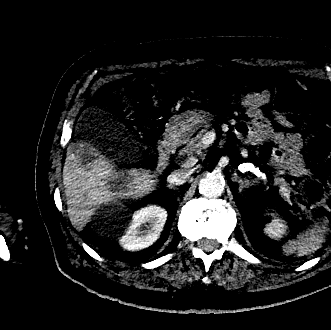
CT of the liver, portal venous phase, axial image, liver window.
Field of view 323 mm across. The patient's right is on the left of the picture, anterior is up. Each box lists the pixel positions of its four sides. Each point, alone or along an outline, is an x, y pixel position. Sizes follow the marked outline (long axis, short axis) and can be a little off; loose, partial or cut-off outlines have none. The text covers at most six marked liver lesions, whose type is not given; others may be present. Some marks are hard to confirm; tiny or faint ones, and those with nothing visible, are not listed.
Findings: Two focal liver lesions are marked on this slice. (1) Round poorly enhancing, hypoattenuating lesion, 23 by 21 mm, in the right lobe, outline (115, 174) (124, 175) (127, 178) (128, 189) (125, 192) (116, 194) (111, 192) (108, 189) (106, 184) (107, 179) (108, 177). (2) 23 by 19 mm poorly enhancing, hypoattenuating lesion in the right lobe, outline (83, 146) (89, 147) (95, 155) (95, 159) (90, 164) (88, 168) (80, 166) (77, 162) (78, 149). Lesion 1 is hypoattenuating to the liver parenchyma by about 40 HU (35 versus 75 HU).
Impression: Two liver lesions in the right lobe, the largest 2.3 cm on this slice.